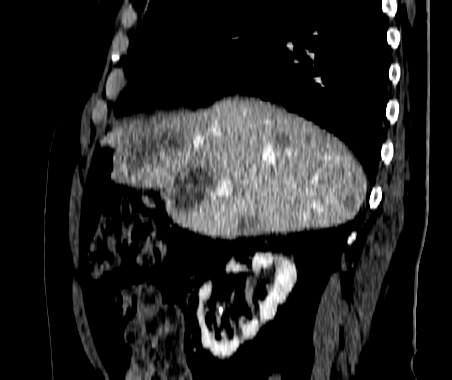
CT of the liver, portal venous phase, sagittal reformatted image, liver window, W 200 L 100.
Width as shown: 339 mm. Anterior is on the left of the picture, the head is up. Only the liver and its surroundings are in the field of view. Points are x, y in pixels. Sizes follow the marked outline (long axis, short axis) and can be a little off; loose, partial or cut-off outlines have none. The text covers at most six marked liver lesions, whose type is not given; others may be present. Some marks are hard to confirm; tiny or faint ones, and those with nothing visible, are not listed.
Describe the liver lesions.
Four marked liver lesions are seen on this plane. (1) Large hypoattenuating mass, in the liver, at (148, 141). (2) 16 by 13 mm hypoattenuating lesion in the right lobe, at (247, 223). (3) Oval hypoattenuating lesion, 13 by 10 mm, in the right lobe, at (282, 138). (4) Hypoattenuating lesion, 12 by 10 mm, in the right hepatic lobe, posteriorly, at (350, 202).
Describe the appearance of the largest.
Lesion 1 measures about 75 HU against about 110 HU in the liver around it. It enhances unevenly, from about 45 to 110 HU. It may consist of adjoining lesions.